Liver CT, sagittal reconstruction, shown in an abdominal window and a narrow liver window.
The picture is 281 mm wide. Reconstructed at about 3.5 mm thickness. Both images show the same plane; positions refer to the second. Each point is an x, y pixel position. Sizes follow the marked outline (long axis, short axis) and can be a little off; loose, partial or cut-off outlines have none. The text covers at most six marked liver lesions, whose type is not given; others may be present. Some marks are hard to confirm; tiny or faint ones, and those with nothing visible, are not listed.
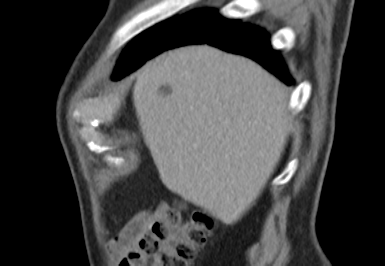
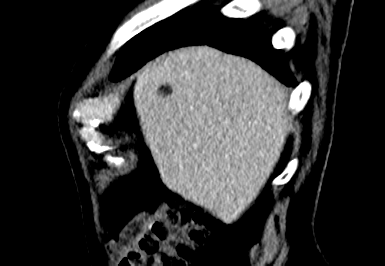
There is a round hypoattenuating lesion in the right hepatic lobe, measuring about 11 by 10 mm. Its attenuation is about 15 HU; the adjacent liver is about 80 HU. It is well defined. It lies at (164, 90).